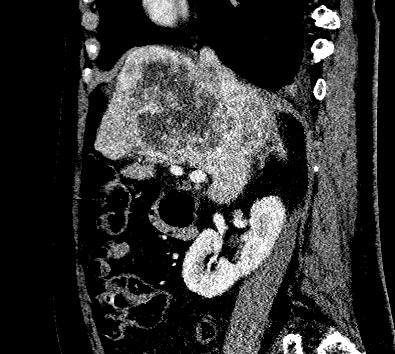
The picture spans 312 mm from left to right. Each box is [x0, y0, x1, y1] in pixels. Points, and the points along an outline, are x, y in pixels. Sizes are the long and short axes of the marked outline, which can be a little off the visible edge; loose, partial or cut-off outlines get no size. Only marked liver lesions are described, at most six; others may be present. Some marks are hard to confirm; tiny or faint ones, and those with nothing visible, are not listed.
CT of the liver with intravenous contrast, portal venous phase, sagittal reconstruction, narrow liver window (level 70, width 200 HU).
On this image: This plane shows at least two marked areas that join into one lesion outside it. (1a) Large hypoattenuating part, in the liver, at (179, 114). (1b) Lobulated faintly hypoattenuating part in the liver, at (247, 115). Part 1a measures about 55 HU against about 95 HU in the liver around it. It is partially enhancing, ranging from about 10 to 115 HU.